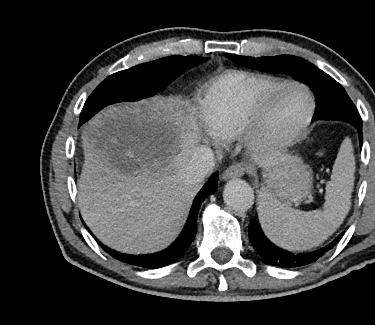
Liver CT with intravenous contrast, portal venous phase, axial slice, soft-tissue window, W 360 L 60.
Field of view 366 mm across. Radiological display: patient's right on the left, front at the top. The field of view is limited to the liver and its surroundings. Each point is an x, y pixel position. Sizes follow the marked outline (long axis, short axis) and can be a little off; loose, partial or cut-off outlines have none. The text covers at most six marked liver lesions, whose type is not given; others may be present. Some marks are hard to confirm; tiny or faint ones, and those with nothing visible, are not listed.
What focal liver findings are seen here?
This slice shows a large hypoattenuating, poorly enhancing mass mainly in the right lobe.
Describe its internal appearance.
Its attenuation is about 40 HU; the adjacent liver is about 75 HU.
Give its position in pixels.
It lies at (131, 140).